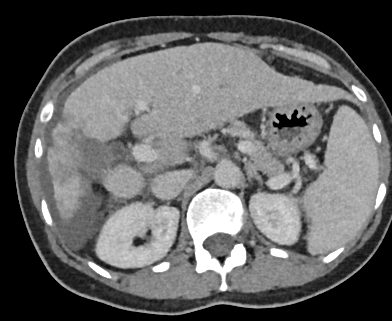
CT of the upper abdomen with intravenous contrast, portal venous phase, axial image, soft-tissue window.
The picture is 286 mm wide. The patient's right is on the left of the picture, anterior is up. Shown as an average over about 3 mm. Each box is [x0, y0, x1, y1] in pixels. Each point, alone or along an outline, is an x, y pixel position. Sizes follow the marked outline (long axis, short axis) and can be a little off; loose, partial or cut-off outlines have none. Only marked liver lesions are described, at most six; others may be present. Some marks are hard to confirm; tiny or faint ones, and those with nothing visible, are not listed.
Findings: This slice shows a hypoattenuating lesion in the right lobe. It measures about 80 HU against about 100 HU in the liver around it. It lies at (64, 158).
IMPRESSION: Hypoattenuating lesion in the right lobe.